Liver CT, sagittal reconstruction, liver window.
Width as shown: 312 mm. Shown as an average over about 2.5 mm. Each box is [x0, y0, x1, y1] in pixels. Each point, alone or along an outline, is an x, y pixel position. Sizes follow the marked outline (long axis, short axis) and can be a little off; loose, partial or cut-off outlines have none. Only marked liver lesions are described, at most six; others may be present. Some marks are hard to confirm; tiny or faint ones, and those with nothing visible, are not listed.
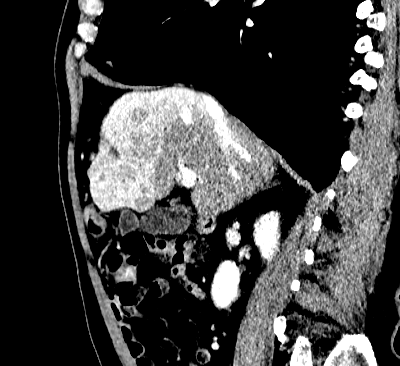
This plane shows five marked areas, which belong to two liver lesions. (1a) Mildly hypoattenuating part, in the liver, at (161, 179). (1b) 22 x 18 mm part in the left liver lobe, outline 135,132 145,132 148,133 151,137 155,138 157,144 154,149 144,154 135,153 131,147 131,137 132,134. (1c) Part in the left lobe, at (124, 173). (1d) 14 x 13 mm part in the left liver lobe, outline 139,108 146,111 147,115 144,121 139,124 136,124 131,119 131,111. (2) Hypoattenuating lesion, 10 x 7 mm, in the left hepatic lobe, outline 112,146 115,147 118,152 117,158 109,154 110,147. Part 1a is hypoattenuating to the liver parenchyma by about 15 HU (65 versus 80 HU).